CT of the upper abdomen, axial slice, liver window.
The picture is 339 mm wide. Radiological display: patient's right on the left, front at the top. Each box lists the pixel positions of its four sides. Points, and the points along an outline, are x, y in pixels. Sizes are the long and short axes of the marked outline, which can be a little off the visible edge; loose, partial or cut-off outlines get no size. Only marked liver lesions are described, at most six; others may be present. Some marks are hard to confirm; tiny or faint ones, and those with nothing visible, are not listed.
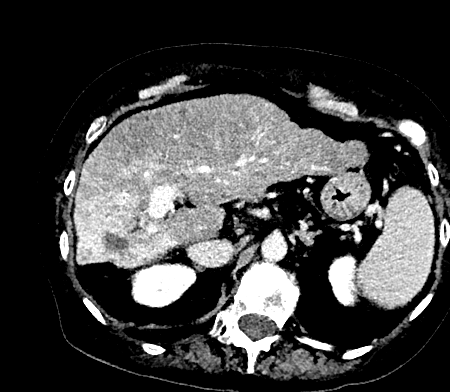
A lobulated hypoattenuating focal lesion is seen in the right liver lobe. It measures about 45 HU against about 100 HU in the liver around it. Its outline is notched, as when neighboring lesions touch. Location on the image: (112, 242).